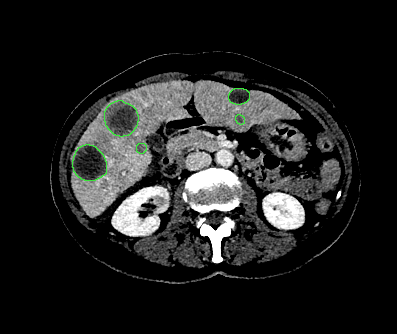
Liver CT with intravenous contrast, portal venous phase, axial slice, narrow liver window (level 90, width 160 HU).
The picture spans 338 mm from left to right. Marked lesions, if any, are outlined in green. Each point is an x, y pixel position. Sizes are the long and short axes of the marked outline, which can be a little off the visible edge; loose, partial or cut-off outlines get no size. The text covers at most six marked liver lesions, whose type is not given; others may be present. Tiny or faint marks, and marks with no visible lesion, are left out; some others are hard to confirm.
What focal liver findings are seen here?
There are five marked areas on this slice; they are parts of four liver lesions. (1) Round hypoattenuating, poorly enhancing mass, 3.1 x 2.7 cm, in the right lobe, at (89, 164). (2a) Rounded poorly enhancing, hypoattenuating part, 3.0 x 2.8 cm, in the right liver lobe, anteriorly, at (121, 119). (3) 1.7 x 1.3 cm hypoattenuating focal lesion in the left liver lobe, subcapsular, at (238, 96). (2b) Hypoattenuating part, 0.8 cm, in the right liver lobe, at (141, 148). (4) 0.8 x 0.6 cm hypoattenuating focal lesion in the left liver lobe, at (240, 119). Lesion 4 is too small to characterize.
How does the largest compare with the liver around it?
Lesion 1 is hypoattenuating to the liver parenchyma by about 65 HU (35 versus 100 HU).